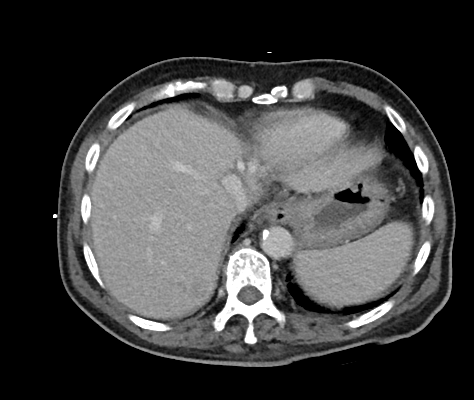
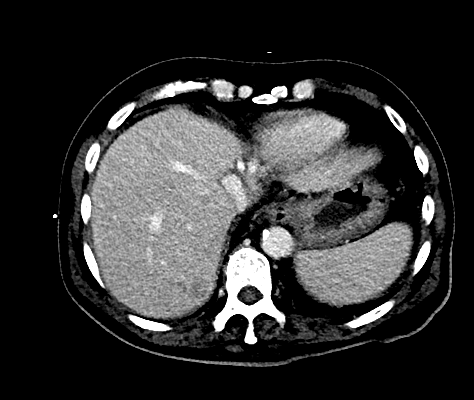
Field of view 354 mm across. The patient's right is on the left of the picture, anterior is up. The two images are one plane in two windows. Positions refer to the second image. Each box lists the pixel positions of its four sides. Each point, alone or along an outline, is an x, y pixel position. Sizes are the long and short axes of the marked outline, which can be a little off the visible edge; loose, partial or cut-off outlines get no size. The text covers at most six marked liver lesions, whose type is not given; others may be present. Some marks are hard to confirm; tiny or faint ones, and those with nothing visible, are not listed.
CT of the liver, portal venous phase, axial slice, soft-tissue window, then liver window.
{"findings": "This slice shows a round slightly hypoattenuating focal lesion in the liver, about 12 by 10 mm.", "appearance": "Its attenuation is about 80 HU; the adjacent liver is about 90 HU.", "position": "It lies within left=191, top=279, right=205, bottom=291.", "impression": "Round slightly hypoattenuating focal lesion in the liver, 1.2 cm on this slice."}